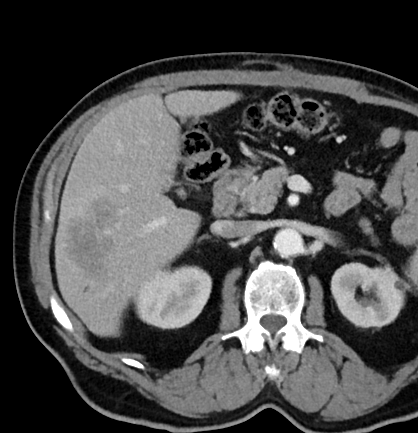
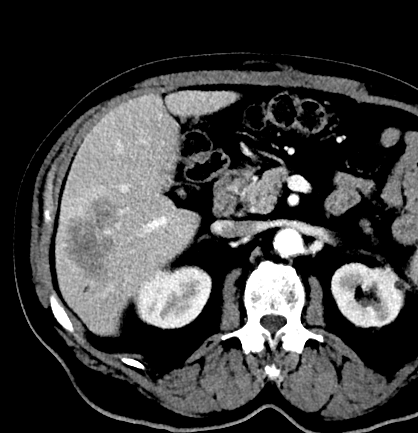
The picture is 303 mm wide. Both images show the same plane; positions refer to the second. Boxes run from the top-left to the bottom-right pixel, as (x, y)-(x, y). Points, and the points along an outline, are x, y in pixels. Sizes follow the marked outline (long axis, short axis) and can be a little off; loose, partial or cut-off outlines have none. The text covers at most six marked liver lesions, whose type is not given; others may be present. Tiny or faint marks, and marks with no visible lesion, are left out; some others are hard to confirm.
Abdominal CT, axial image, soft-tissue window, then liver window.
{"findings": "A hypoattenuating mass is seen in the right liver lobe; it measures about 61 by 36 mm on this slice.", "appearance": "Its attenuation is about 65 HU; the adjacent liver is about 95 HU.", "position": "(65, 198)-(116, 281).", "impression": "Hypoattenuating mass, 6.1 cm, in the right liver lobe."}